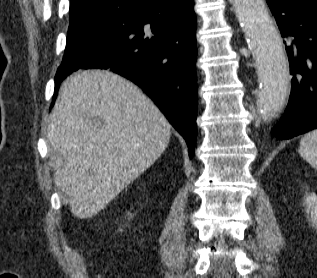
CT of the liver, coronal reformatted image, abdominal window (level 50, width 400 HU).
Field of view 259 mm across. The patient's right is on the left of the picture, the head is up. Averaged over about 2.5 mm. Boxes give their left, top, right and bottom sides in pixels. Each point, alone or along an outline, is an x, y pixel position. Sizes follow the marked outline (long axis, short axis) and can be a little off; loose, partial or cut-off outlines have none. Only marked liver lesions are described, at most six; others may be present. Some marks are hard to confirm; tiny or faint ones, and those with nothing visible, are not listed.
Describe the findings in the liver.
An ovoid hypoattenuating lesion is seen in the right lobe; it measures about 2.2 x 1.4 cm on this plane.
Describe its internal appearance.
Its attenuation is about 60 HU; the adjacent liver is about 95 HU.
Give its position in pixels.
Its outline runs through (82, 111) (89, 111) (92, 115) (100, 116) (105, 123) (100, 129) (92, 130) (80, 115).